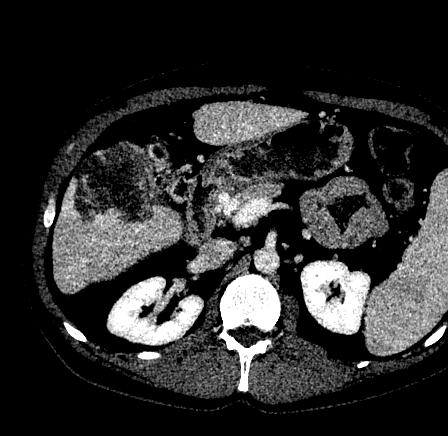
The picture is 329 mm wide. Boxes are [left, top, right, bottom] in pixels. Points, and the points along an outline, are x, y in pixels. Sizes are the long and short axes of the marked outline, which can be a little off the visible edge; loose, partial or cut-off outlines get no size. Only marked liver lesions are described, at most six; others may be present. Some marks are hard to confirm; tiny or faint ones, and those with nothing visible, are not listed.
CT of the liver with intravenous contrast, portal venous phase, transverse slice, liver window, W 150 L 100.
- Findings: A large hypoattenuating lesion is seen mainly in the right lobe.
- Appearance: Its attenuation is about 50 HU; the adjacent liver is about 115 HU. It is partially enhancing.
- Position: It lies at (120, 179).
- Impression: Large hypoattenuating lesion mainly in the right lobe on this slice.